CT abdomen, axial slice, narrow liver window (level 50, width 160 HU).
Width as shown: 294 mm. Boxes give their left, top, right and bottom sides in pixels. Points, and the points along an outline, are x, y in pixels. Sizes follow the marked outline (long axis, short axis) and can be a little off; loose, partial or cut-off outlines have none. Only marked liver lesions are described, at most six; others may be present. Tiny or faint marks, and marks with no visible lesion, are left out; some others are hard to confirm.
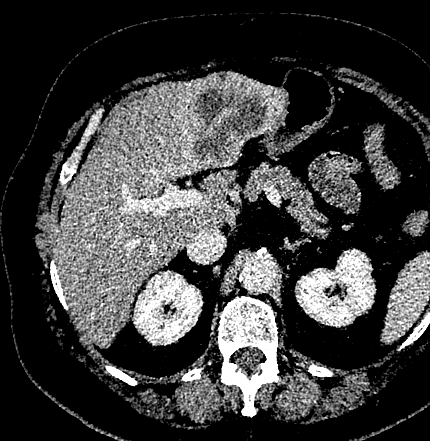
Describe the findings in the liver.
A hypoattenuating lesion is seen in the left lobe; it measures about 60 x 49 mm on this slice.
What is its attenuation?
It is hypoattenuating to the liver parenchyma by about 35 HU (35 versus 70 HU).
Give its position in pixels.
Its outline runs through (220, 74) (232, 75) (242, 80) (246, 84) (247, 90) (260, 99) (266, 110) (263, 122) (258, 130) (242, 140) (228, 156) (219, 159) (210, 156) (200, 156) (195, 151) (194, 143) (195, 131) (201, 121) (195, 111) (196, 98) (202, 91) (212, 85) (217, 76).